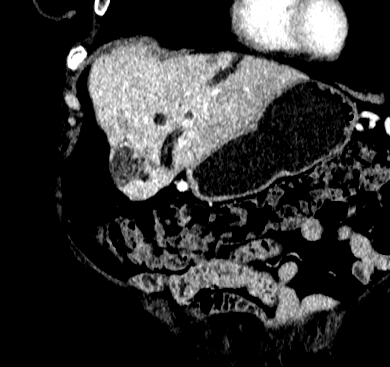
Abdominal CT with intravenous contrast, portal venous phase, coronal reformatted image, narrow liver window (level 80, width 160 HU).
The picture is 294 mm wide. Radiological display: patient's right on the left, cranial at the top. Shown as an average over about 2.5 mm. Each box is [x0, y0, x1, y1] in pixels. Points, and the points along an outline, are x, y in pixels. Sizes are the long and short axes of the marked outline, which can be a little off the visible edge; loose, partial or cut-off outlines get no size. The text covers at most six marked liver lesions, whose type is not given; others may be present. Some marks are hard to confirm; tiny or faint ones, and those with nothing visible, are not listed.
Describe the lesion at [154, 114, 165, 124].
Hypoattenuating lesion in the liver, about 10 by 9 mm. Its attenuation is about 25 HU; the adjacent liver is about 120 HU. Its margin is well defined.
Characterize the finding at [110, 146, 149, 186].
Round hypoattenuating mass in the right liver lobe, subcapsular, about 34 by 30 mm. Its attenuation is about 50 HU; the adjacent liver is about 120 HU. It is partially enhancing, ranging from about 30 to 85 HU. It is well defined.